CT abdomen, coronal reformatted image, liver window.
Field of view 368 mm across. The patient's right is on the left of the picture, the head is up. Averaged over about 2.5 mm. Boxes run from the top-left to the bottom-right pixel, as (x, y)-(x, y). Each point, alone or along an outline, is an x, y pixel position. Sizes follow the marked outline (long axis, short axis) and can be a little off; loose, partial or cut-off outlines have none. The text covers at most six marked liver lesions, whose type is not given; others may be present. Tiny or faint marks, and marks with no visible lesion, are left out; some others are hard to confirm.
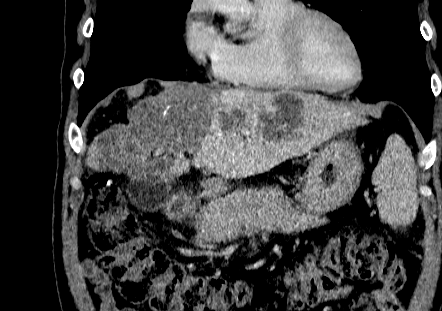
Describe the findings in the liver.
One marked liver lesion appears as two separate parts on this plane. (1a) Large hypoattenuating part, in the liver, at (156, 125). (1b) Hypoattenuating part, 48 x 35 mm, in the left lobe, within (258, 89)-(304, 142).
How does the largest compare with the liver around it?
Part 1a's attenuation is about 45 HU; the adjacent liver is about 80 HU. Its outline is notched, as when neighboring lesions touch.